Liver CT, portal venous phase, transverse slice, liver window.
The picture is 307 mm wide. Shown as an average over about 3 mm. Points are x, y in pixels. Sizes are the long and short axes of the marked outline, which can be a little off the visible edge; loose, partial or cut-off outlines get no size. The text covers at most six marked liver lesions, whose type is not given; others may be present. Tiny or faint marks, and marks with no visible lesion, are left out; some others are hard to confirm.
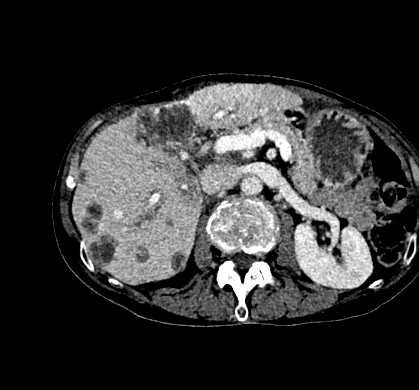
There are seven marked areas on this slice; they are parts of six liver lesions. (1) 4.6 x 3.1 cm hypoattenuating, poorly enhancing lesion in the liver, at (168, 127). (2a) Rounded hypoattenuating, poorly enhancing part, 2.3 x 2.0 cm, in the right hepatic lobe, toward the back, at (101, 250). (2b) 2.4 x 1.3 cm ovoid hypoattenuating, poorly enhancing part in the right lobe, at (90, 223). (3) Rounded poorly enhancing, hypoattenuating lesion, 1.3 x 1.1 cm, in the right liver lobe, posteriorly, abutting the liver capsule, at (178, 260). (4) 1.1 x 1.0 cm rounded hypoattenuating lesion in the right hepatic lobe, toward the back, at (142, 255). (5) Hypoattenuating focal lesion, in the right liver lobe, at (82, 176). Lesion 1 measures about 50 HU against about 95 HU in the liver around it.